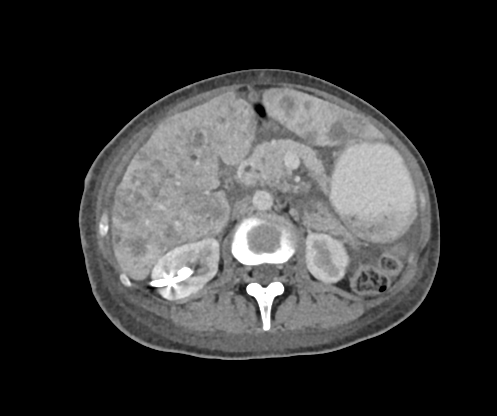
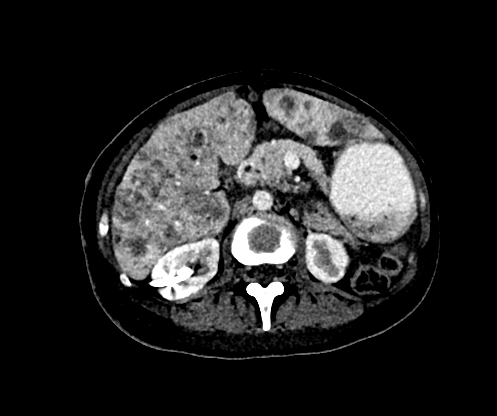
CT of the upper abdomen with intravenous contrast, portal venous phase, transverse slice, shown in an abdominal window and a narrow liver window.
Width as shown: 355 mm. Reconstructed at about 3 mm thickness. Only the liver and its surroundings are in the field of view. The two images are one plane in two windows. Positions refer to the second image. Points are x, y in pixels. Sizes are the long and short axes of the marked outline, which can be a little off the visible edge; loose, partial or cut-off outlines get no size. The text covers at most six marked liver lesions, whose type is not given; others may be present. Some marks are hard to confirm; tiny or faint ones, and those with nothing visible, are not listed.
Description: One marked liver lesion appears as at least seven separate parts on this slice. (1a) Large mildly hypoattenuating part mostly in the right hepatic lobe, at (152, 182). (1b) Hypoattenuating part in the left hepatic lobe, at (290, 106). (1c) Hypoattenuating part in the left hepatic lobe, at (319, 133). (1d) Hypoattenuating part in the liver, at (193, 139). (1e) 17 x 15 mm round poorly enhancing, hypoattenuating part in the right lobe, at (138, 245). (1f) 9 mm hypoattenuating part in the right lobe, at (171, 234). Part 1a is hypoattenuating to the liver parenchyma by about 15 HU (85 versus 100 HU). It may consist of adjoining lesions.